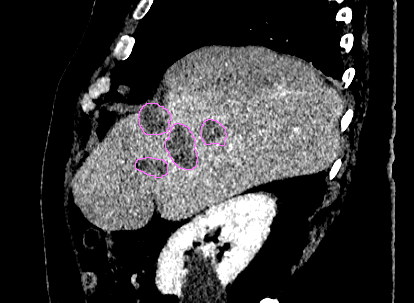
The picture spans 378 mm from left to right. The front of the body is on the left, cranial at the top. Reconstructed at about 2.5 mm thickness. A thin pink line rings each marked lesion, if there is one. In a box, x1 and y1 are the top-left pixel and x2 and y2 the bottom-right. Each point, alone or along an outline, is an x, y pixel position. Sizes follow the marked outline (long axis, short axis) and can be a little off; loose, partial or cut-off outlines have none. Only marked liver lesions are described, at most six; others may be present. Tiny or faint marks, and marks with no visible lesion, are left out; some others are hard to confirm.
CT of the liver, sagittal reformat, narrow liver window (level 60, width 160 HU).
Findings: One marked liver lesion appears as four separate parts on this plane. (1a) 43 by 26 mm oval hypoattenuating part in the right hepatic lobe, at (181, 144). (1b) Round hypoattenuating part, 30 by 28 mm, in the right hepatic lobe, at (153, 119). (1c) 26 by 21 mm hypoattenuating part in the right hepatic lobe, at (212, 132). (1d) Ovoid hypoattenuating part, 29 by 16 mm, in the right liver lobe, at (150, 166). Part 1a is hypoattenuating to the liver parenchyma by about 45 HU (40 versus 85 HU).